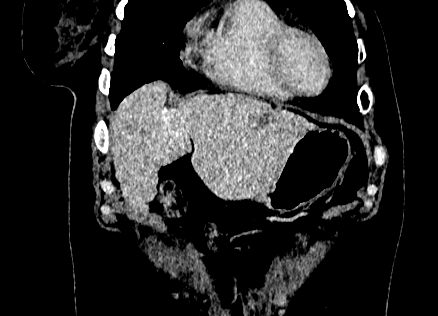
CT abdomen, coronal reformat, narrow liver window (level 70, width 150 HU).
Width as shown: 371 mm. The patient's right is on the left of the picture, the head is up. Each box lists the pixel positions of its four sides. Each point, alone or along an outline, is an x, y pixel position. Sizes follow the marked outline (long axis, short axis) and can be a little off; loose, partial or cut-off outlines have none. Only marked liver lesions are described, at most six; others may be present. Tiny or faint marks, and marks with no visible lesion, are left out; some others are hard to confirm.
On this image: Two focal liver lesions are marked on this plane. (1) Hypoattenuating lesion in the left liver lobe, at (267, 118). (2) Hypoattenuating focal lesion in the liver, at (143, 132). Lesion 1 measures about 55 HU against about 85 HU in the liver around it.
Summary: Multiple liver lesions.